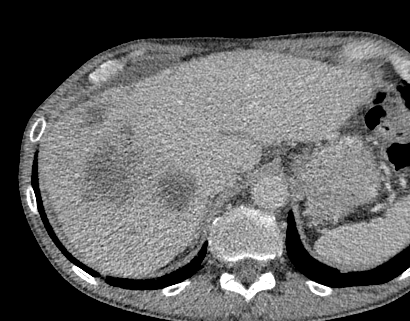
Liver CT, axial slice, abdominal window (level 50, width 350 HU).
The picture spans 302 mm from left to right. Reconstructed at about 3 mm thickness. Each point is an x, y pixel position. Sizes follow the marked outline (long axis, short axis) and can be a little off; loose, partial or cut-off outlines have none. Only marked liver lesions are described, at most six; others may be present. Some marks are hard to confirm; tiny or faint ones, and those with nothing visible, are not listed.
This slice shows at least three marked areas that join into one lesion outside it. (1a) Hypoattenuating part, 53 by 45 mm, in the right liver lobe, at (112, 175). (1b) 32 by 31 mm round hypoattenuating part mostly in the right hepatic lobe, at (175, 190). (1c) Hypoattenuating part, 24 by 18 mm, in the right hepatic lobe, at (96, 111). Part 1a's attenuation is about 45 HU; the adjacent liver is about 80 HU.